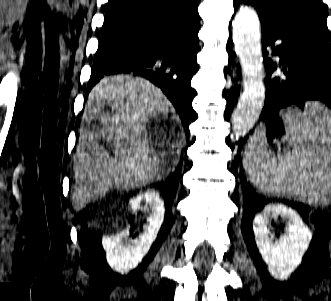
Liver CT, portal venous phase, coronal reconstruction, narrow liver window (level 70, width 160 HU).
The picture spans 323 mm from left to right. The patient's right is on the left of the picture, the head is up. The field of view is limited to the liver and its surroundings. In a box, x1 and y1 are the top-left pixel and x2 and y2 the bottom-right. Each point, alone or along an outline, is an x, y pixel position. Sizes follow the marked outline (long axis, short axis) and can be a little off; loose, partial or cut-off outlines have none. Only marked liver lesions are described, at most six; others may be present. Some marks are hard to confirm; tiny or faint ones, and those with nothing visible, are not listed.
On this image: This plane shows two marked areas that join into one lesion outside it. (1a) Ovoid hypoattenuating part, 6.7 x 3.8 cm, mainly in the right lobe, subcapsular, outline 158,109 161,109 162,111 168,111 177,119 183,137 181,151 174,169 170,171 167,175 163,175 162,177 158,177 157,175 155,175 154,164 149,157 147,143 143,134 144,123 148,119 150,119. (1b) Hypoattenuating part in the right hepatic lobe, at (112, 146). Part 1a measures about 25 HU against about 75 HU in the liver around it. Its attenuation is heterogeneous, from about -5 to 55 HU.